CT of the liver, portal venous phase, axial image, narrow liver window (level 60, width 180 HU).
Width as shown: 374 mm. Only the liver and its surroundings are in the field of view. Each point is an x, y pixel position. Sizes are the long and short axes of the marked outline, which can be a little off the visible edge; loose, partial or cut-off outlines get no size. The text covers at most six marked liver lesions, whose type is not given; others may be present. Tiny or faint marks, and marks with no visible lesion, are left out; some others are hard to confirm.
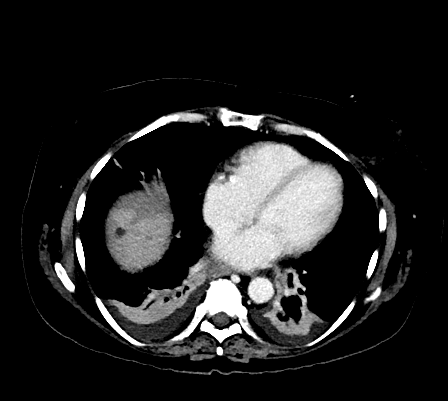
- Findings: This slice shows a hypoattenuating lesion in the right liver lobe, about 9 mm. It is too small to characterize.
- Position: (119, 232).
- Impression: Hypoattenuating lesion, 9 mm, in the right liver lobe.